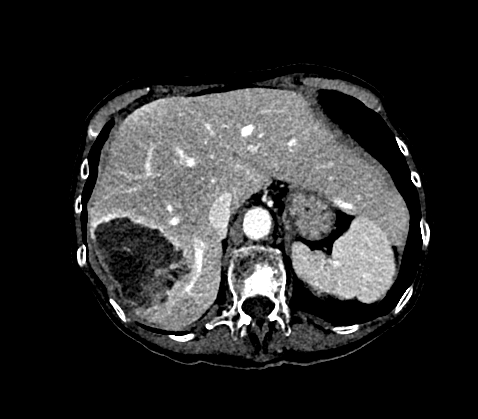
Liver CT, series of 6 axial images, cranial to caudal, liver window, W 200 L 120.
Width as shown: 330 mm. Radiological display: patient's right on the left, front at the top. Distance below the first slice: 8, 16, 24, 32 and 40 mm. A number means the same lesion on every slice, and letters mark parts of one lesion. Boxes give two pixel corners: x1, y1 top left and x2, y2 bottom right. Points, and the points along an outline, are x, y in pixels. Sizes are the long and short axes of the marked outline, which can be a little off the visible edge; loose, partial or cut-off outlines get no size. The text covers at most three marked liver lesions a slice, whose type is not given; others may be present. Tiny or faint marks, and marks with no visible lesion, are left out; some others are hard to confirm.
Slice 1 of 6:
(1) A hypoattenuating lesion is seen in the right hepatic lobe; it measures about 7.1 x 5.5 cm on this slice. It is hypoattenuating to the liver parenchyma by about 90 HU (50 versus 140 HU). It is heterogeneous, ranging from about 25 to 100 HU. It lies within x1=95 y1=219 x2=188 y2=306.
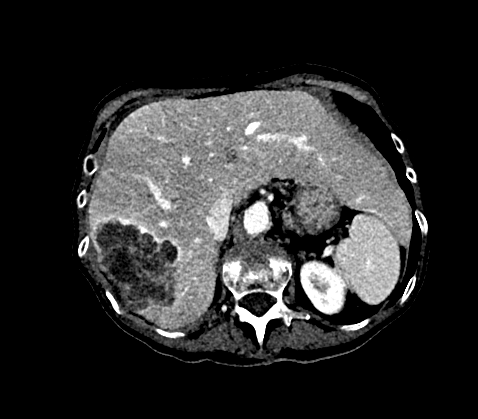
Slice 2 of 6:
(1) There is an oval hypoattenuating mass lesion in the right liver lobe, measuring about 7.3 x 5.1 cm. It is hypoattenuating to the liver parenchyma by about 75 HU (65 versus 140 HU). Its attenuation is heterogeneous, from about 35 to 105 HU. It lies within x1=96 y1=222 x2=176 y2=308.
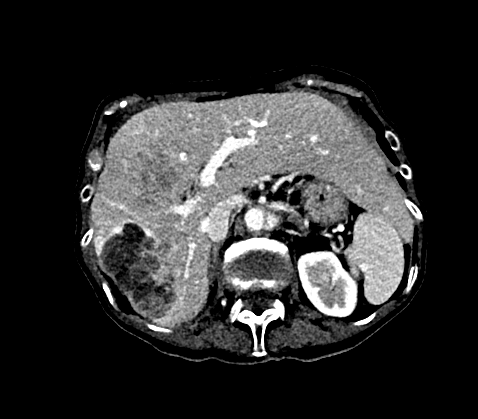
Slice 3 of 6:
This slice shows two marked liver lesions. (1) Hypoattenuating lesion, 6.8 x 4.7 cm, in the right lobe, abutting the liver capsule, within x1=100 y1=224 x2=175 y2=316. (2) Hypoattenuating lesion mostly in the right hepatic lobe, at (158, 177). This slice passes near its upper end. Lesion 1 is hypoattenuating to the liver parenchyma by about 75 HU (65 versus 140 HU). It is heterogeneous, ranging from about 30 to 120 HU.
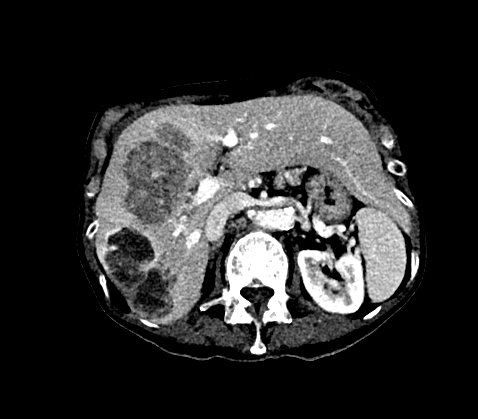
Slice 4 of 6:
Two marked liver lesions are seen on this slice. (2) Hypoattenuating mass lesion, 7.2 x 4.4 cm, mostly in the right hepatic lobe, within x1=125 y1=124 x2=189 y2=225. (1) 6.7 x 3.6 cm hypoattenuating mass in the right liver lobe, subcapsular, within x1=104 y1=228 x2=175 y2=318. Lesion 2 is hypoattenuating to the liver parenchyma by about 45 HU (100 versus 145 HU).
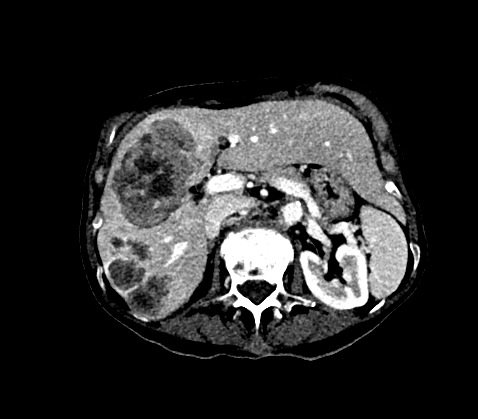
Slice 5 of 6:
There are four marked areas on this slice; they are parts of two liver lesions. (2) Oval hypoattenuating mass lesion, 7.7 x 5.2 cm, mostly in the right hepatic lobe, within x1=112 y1=120 x2=199 y2=227. (1a) 4.9 x 2.9 cm hypoattenuating part in the right lobe, posteriorly, within x1=108 y1=257 x2=166 y2=314. (1b) 1.4 x 1.0 cm hypoattenuating part in the right hepatic lobe, within x1=130 y1=243 x2=147 y2=259. Lesion 2's attenuation is about 90 HU; the adjacent liver is about 145 HU. It is heterogeneous, ranging from about 35 to 120 HU.
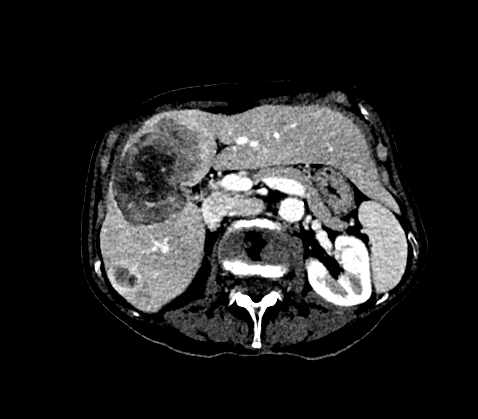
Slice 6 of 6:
Two marked liver lesions are seen on this slice. (2) Ovoid hypoattenuating mass, 7.8 x 5.4 cm, mostly in the right hepatic lobe, within x1=112 y1=118 x2=200 y2=224. (1) Ovoid hypoattenuating lesion, in the right lobe, toward the back, at (122, 276). This slice passes near its lower end. Lesion 2's attenuation is about 80 HU; the adjacent liver is about 145 HU. It is heterogeneous, ranging from about 30 to 120 HU.
Impression: Marked liver lesions in the right lobe, with areas that join one another between slices. The largest connected area by volume spans 66 mm transverse, 70 mm anteroposterior and 72 mm craniocaudal, volume about 130 mL.